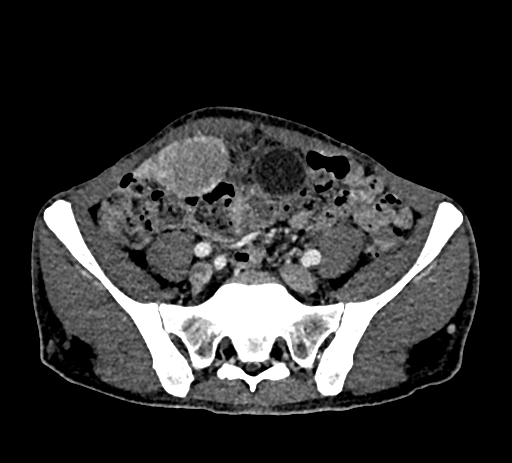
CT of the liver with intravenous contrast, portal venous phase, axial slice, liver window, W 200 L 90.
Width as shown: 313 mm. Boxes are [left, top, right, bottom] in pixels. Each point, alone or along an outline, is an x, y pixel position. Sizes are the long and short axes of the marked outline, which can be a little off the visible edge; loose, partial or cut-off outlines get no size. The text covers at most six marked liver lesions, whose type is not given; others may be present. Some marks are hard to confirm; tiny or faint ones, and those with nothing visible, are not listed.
There is an ovoid mass in the liver. This slice passes near its lower end. Position: (191, 168).